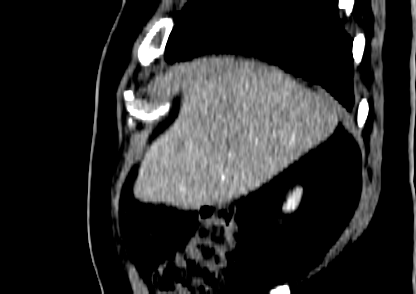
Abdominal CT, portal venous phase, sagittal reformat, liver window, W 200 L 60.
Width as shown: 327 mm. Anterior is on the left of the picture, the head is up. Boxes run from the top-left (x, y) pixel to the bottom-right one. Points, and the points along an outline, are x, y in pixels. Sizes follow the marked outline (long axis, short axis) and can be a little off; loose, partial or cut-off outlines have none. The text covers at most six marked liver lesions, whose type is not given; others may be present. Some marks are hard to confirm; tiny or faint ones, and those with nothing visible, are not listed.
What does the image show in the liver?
An ovoid hypoattenuating focal lesion is seen in the right hepatic lobe; it measures about 10 x 7 mm on this plane.
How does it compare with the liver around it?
It measures about 60 HU against about 85 HU in the liver around it.
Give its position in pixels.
Position: (176, 141) to (183, 152).